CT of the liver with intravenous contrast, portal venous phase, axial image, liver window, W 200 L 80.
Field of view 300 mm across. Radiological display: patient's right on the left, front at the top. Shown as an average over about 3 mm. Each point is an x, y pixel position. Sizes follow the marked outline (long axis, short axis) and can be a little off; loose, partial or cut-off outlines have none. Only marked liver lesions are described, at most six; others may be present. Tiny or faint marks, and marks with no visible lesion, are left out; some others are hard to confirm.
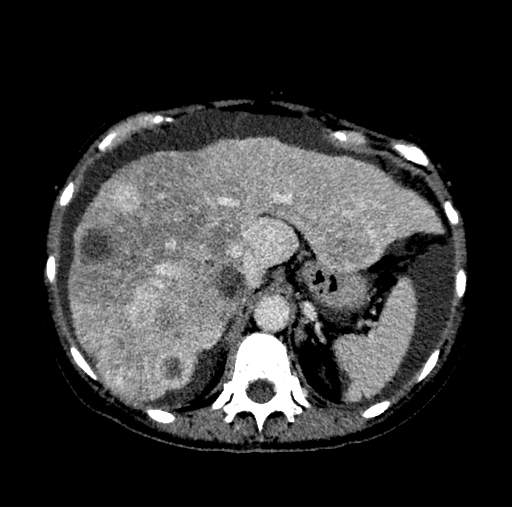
- Findings: This slice shows at least five marked liver lesions. (1) Hypoattenuating lesion, in the right hepatic lobe, at (97, 247). (2) Slightly hypoattenuating focal lesion, in the liver, at (347, 251). (3) 22 x 19 mm rounded poorly enhancing, hypoattenuating lesion in the liver, at (229, 282). (4) Hypoattenuating focal lesion in the right lobe, at (169, 323). This slice passes near its upper end. (5) Rounded hypoattenuating, poorly enhancing lesion, 14 x 13 mm, in the right lobe, at (173, 368).
- Impression: Multiple liver lesions. All are hypoattenuating to the liver.